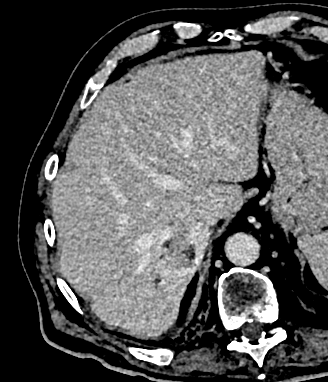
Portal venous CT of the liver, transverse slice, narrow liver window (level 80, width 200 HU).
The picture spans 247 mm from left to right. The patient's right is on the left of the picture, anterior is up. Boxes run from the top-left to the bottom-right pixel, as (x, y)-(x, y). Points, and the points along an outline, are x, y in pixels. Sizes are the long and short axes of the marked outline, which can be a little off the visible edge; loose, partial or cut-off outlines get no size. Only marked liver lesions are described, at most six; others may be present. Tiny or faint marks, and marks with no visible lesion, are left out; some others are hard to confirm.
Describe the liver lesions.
A lobulated hypoattenuating lesion is seen mainly in the right lobe.
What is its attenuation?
It is hypoattenuating to the liver parenchyma by about 25 HU (90 versus 115 HU). It enhances only in part, measuring from about 30 to 110 HU. Its outline is notched, as when neighboring lesions touch.
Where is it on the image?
It lies at (178, 252).